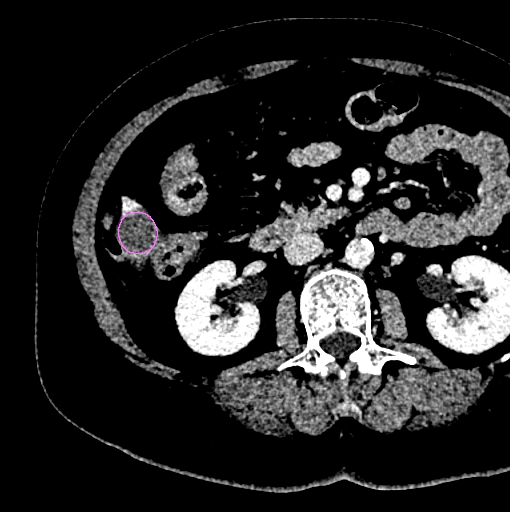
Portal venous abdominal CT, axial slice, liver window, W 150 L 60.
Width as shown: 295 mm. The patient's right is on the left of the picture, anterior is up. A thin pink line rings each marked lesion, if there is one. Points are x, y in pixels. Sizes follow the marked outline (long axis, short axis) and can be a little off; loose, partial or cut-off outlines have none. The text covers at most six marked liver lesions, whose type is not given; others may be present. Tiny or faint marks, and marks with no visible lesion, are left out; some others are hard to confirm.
{"findings": "Round lesion in the right liver lobe, about 24 x 22 mm.", "impression": "Round lesion, 2.4 cm, in the right liver lobe."}